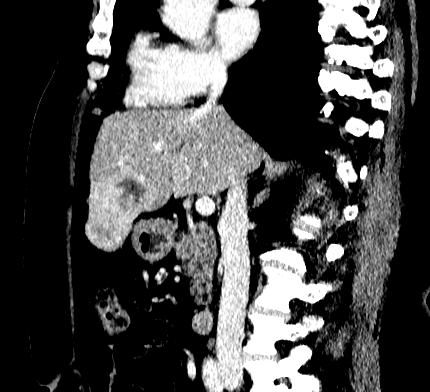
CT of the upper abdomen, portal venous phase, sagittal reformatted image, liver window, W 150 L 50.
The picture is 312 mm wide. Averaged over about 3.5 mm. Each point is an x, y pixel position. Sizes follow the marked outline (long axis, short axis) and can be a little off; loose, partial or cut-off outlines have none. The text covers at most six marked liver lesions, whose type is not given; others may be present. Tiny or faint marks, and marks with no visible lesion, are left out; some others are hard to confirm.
- Findings: This plane shows a hypoattenuating lesion in the left lobe, about 24 x 19 mm.
- Appearance: Its attenuation is about 40 HU; the adjacent liver is about 85 HU. It is partially enhancing, ranging from about 15 to 80 HU.
- Impression: Hypoattenuating lesion in the left lobe, up to 2.4 cm here.